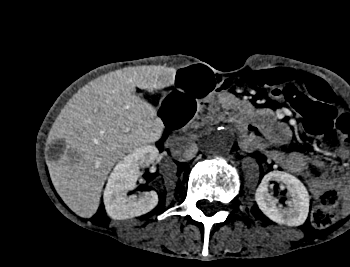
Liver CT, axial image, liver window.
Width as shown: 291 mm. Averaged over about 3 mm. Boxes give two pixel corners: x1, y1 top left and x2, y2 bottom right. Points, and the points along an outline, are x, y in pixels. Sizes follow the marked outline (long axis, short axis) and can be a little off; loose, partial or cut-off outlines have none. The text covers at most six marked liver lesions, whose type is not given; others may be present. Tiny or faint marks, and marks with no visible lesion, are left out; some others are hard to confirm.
{"findings": "Lobulated hypoattenuating lesion in the right liver lobe, about 2.9 x 1.9 cm overall.", "appearance": "It measures about 60 HU against about 95 HU in the liver around it. It could be a cluster of lesions or two adjacent lesions that have merged.", "position": "It lies within x1=45 y1=139 x2=79 y2=161.", "impression": "Lobulated hypoattenuating lesion in the right liver lobe, up to 2.9 cm here."}